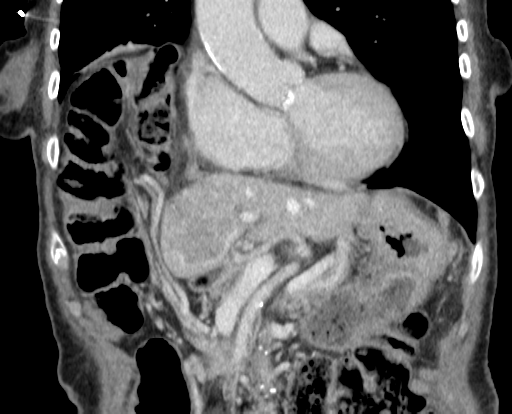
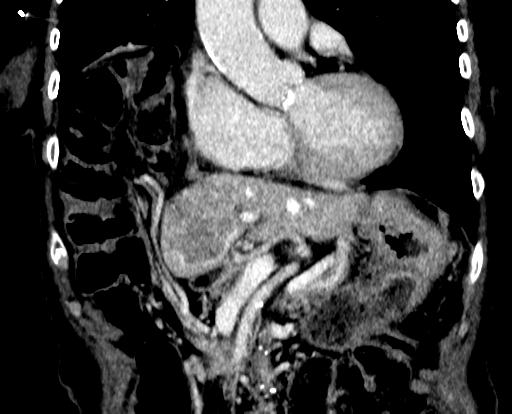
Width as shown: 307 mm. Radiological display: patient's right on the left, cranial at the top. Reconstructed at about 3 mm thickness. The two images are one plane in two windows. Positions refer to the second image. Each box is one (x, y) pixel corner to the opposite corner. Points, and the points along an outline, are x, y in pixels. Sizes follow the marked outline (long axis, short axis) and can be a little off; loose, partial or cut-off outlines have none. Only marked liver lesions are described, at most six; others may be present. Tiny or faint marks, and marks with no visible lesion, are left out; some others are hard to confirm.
Abdominal CT with intravenous contrast, portal venous phase, coronal reformat, soft-tissue window, then liver window.
{"findings": "This plane shows a slightly hypoattenuating lesion in the liver.", "appearance": "It measures about 95 HU against about 105 HU in the liver around it.", "position": "It lies at (201, 239).", "impression": "Slightly hypoattenuating lesion in the liver."}